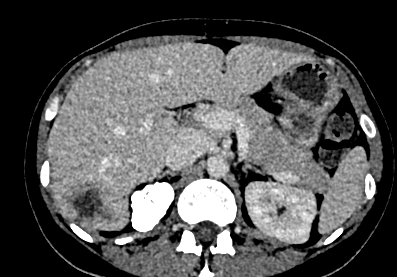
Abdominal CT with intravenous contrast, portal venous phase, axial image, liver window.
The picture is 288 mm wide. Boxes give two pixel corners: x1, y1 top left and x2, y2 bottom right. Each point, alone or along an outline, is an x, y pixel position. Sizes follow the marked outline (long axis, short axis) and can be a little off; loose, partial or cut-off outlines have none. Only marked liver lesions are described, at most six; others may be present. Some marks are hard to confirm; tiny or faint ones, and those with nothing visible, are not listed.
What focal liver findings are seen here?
A hypoattenuating mass lesion is seen in the right liver lobe, posteriorly.
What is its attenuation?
It measures about 55 HU against about 95 HU in the liver around it. It is partially enhancing, ranging from about 20 to 90 HU.
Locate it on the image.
It lies at (90, 201).